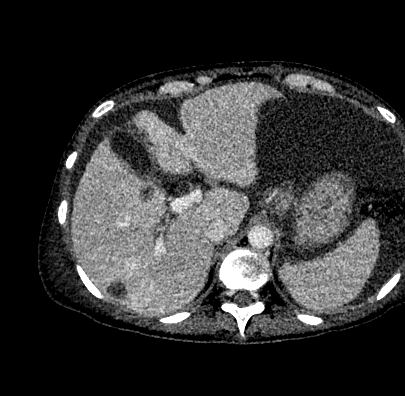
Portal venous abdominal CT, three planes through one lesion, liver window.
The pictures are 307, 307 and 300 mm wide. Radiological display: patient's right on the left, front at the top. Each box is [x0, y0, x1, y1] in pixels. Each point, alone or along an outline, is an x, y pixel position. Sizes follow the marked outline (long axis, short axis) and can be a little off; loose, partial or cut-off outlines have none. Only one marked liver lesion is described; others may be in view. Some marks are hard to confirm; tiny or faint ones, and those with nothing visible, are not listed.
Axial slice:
A poorly enhancing, hypoattenuating focal lesion is seen in the right liver lobe; it measures about 12 x 10 mm on this slice. It measures about 55 HU against about 110 HU in the liver around it. Its margin is well defined. Location on the image: [140, 186, 153, 199].
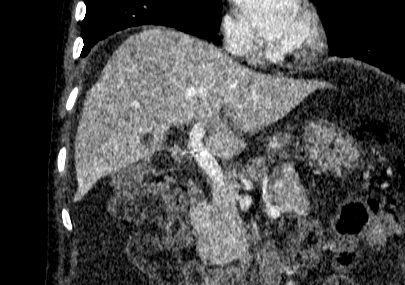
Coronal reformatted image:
12 x 10 mm. Its bounding box is [140, 132, 153, 147].
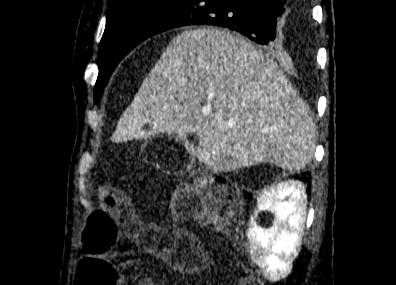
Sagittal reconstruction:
14 x 10 mm. Location on the image: [186, 132, 199, 147].
Impression: The lesion spans 11 mm transverse, 11 mm anteroposterior and 12 mm craniocaudal, volume about 0.75 mL.